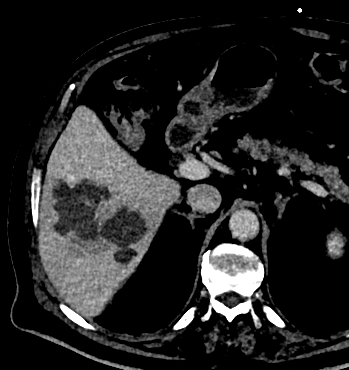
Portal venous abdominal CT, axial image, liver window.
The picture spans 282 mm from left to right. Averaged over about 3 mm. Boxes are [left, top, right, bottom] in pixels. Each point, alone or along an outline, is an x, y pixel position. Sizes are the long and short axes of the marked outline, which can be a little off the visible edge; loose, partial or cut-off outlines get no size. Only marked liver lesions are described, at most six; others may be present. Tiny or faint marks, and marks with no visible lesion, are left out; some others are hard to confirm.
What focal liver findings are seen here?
Large lobulated hypoattenuating mass lesion in the right liver lobe.
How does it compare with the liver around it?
Its attenuation is about 35 HU; the adjacent liver is about 95 HU. It is partially enhancing, ranging from about 20 to 80 HU. It may consist of adjoining lesions. It is well circumscribed.
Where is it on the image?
Position: (91, 227).